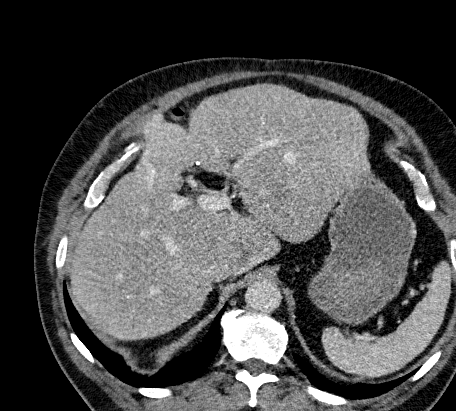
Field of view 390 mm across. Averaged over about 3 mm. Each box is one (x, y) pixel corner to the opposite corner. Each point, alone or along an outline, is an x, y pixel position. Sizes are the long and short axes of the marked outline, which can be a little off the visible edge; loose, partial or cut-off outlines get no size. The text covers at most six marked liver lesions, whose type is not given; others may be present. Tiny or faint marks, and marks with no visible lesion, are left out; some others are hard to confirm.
CT of the upper abdomen, portal venous phase, axial slice, soft-tissue window.
On this image: This slice shows a hypoattenuating lesion in the liver. Its attenuation is about 60 HU; the adjacent liver is about 85 HU. It enhances only in part, measuring from about 20 to 100 HU. It lies at (239, 255).
IMPRESSION: Hypoattenuating lesion in the liver.